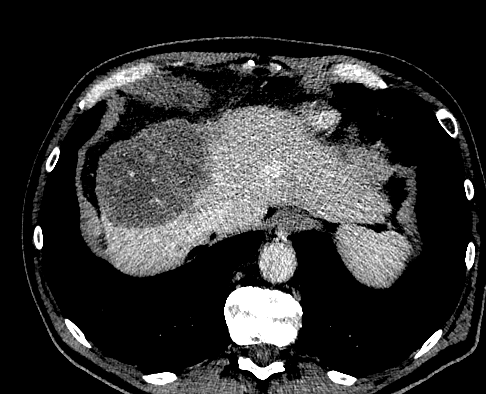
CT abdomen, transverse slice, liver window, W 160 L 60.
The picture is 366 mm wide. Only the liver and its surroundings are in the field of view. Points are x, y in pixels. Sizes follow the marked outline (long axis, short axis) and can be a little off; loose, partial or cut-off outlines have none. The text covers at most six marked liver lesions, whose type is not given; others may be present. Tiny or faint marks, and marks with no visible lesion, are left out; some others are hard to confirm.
{"findings": "Oval hypoattenuating lesion mostly in the right hepatic lobe, subcapsular, about 96 x 71 mm.", "appearance": "Its attenuation is about 40 HU; the adjacent liver is about 85 HU.", "impression": "Oval hypoattenuating lesion, 9.6 cm, mostly in the right hepatic lobe."}